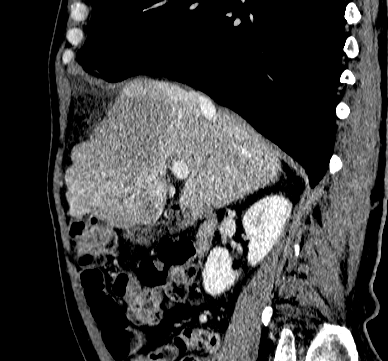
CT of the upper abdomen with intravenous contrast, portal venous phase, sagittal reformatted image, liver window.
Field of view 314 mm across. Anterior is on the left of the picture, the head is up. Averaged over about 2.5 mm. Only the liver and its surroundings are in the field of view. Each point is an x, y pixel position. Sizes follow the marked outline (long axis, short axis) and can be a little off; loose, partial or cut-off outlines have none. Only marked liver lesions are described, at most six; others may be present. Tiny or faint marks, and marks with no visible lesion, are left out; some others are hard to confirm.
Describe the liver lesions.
A large lobulated mildly hypoattenuating lesion is seen mostly in the left hepatic lobe.
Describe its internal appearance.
It is hypoattenuating to the liver parenchyma by about 10 HU (65 versus 75 HU). It could be a cluster of lesions or two adjacent lesions that have merged.
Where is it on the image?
It lies at (139, 124).